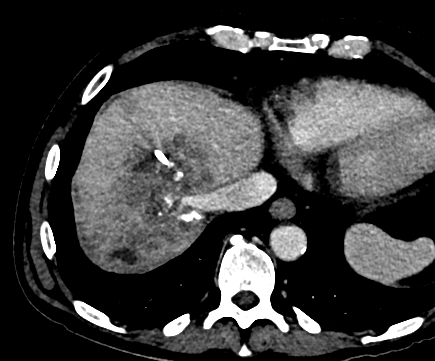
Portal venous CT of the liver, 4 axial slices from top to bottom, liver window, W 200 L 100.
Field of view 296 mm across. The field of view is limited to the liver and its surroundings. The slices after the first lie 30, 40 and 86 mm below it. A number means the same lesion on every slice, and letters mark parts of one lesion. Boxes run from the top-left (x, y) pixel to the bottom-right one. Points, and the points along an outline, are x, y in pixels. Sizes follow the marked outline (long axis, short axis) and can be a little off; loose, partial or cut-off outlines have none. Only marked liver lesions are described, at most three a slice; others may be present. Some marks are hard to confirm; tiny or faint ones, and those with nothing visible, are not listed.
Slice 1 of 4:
(1) A large lobulated hypoattenuating lesion is seen mainly in the right lobe. Its attenuation is about 75 HU; the adjacent liver is about 105 HU. Its attenuation is heterogeneous, from about 35 to 110 HU. It lies at (150, 188).
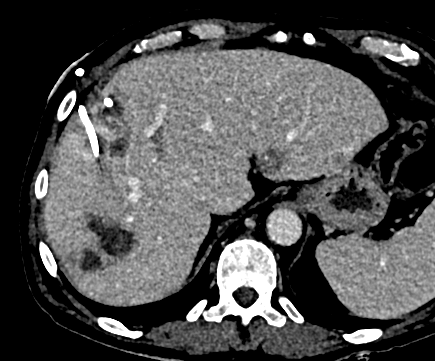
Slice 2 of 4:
This slice shows at least five marked liver lesions. (1) Lobulated hypoattenuating lesion, in the right hepatic lobe, toward the back, at (113, 241). This slice passes near its lower end. (2) Hypoattenuating focal lesion, 20 by 16 mm, in the liver, within (258, 148) to (284, 174). (3) Hypoattenuating lesion in the right lobe, toward the front, at (112, 116). Lesion 1's attenuation is about 35 HU; the adjacent liver is about 110 HU. It is partially enhancing, ranging from about 15 to 80 HU.
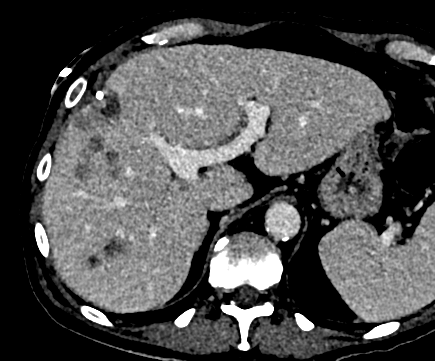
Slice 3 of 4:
This slice shows four marked areas, which belong to three liver lesions. (4) Hypoattenuating lesion in the right liver lobe, at (83, 171). This slice passes near its upper end. (3) Poorly enhancing, hypoattenuating mass in the right liver lobe, anteriorly, at (109, 110). (1a) Hypoattenuating, poorly enhancing part, in the right hepatic lobe, toward the back, at (114, 247). It is larger on the slices above. Lesion 4 measures about 75 HU against about 110 HU in the liver around it. Its outline is notched, as when neighboring lesions touch.
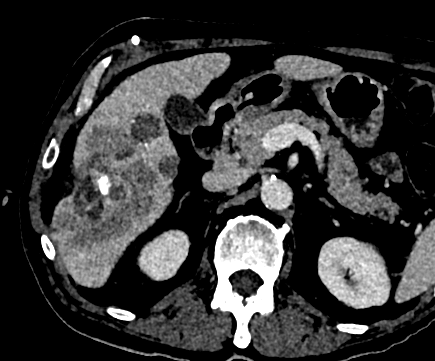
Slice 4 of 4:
(4) This slice shows a large lobulated hypoattenuating mass mainly in the right lobe. It measures about 75 HU against about 110 HU in the liver around it. Its attenuation is heterogeneous, from about 40 to 115 HU. Location on the image: (113, 187).
Impression: These slices show five marked liver lesions in both lobes.